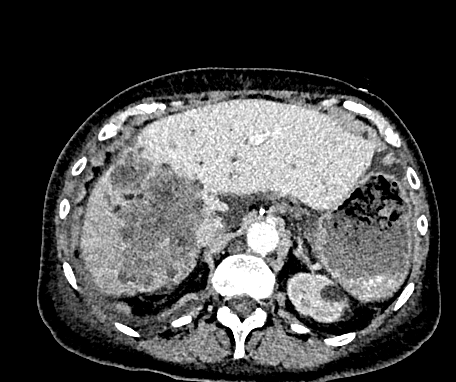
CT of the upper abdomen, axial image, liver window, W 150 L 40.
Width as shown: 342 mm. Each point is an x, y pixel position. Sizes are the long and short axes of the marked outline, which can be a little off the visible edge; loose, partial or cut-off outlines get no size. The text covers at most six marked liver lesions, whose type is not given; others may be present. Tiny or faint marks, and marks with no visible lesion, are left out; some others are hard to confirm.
This slice shows a hypoattenuating mass mostly in the right hepatic lobe, about 105 by 64 mm. It measures about 40 HU against about 70 HU in the liver around it.